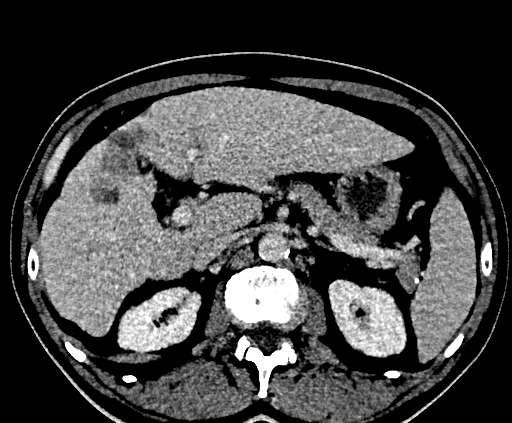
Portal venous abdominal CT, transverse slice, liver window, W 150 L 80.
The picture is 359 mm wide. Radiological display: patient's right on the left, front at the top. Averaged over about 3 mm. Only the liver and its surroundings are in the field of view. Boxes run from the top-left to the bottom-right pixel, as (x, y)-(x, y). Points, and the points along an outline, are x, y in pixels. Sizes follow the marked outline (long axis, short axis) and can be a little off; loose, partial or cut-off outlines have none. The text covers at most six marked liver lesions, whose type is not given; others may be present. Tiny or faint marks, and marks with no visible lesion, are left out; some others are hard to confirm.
This slice shows two marked areas that join into one lesion outside it. (1a) Hypoattenuating part in the right hepatic lobe, toward the front, at (117, 160). This slice passes near its lower end. (1b) Poorly enhancing, hypoattenuating part in the right lobe, at (105, 194). It is larger on the slices above. Part 1a is hypoattenuating to the liver parenchyma by about 30 HU (65 versus 95 HU).